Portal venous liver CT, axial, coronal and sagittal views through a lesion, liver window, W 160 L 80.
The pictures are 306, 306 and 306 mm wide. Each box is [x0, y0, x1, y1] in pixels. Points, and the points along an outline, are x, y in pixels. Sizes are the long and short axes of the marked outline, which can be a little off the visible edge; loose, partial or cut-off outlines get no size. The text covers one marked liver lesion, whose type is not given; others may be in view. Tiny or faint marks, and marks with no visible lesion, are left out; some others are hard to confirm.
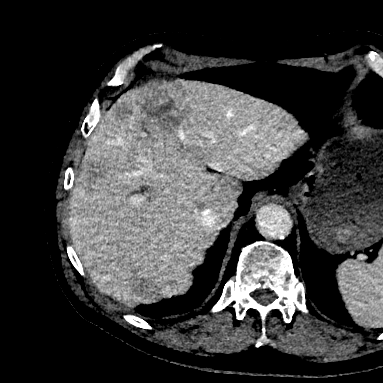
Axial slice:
This slice shows a hypoattenuating lesion in the liver. It is hypoattenuating to the liver parenchyma by about 20 HU (70 versus 90 HU). It lies at (159, 115).
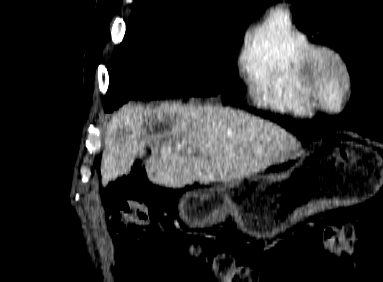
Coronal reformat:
Location on the image: (160, 129).
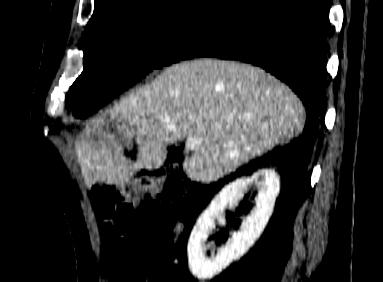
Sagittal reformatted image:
It lies at (114, 131).
Impression: Hypoattenuating lesion in the liver.